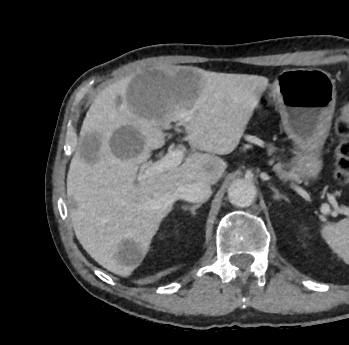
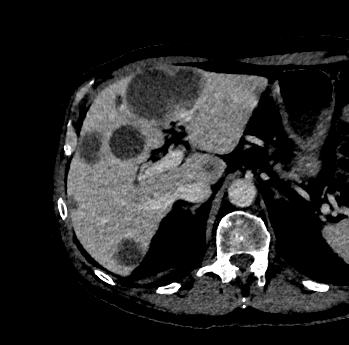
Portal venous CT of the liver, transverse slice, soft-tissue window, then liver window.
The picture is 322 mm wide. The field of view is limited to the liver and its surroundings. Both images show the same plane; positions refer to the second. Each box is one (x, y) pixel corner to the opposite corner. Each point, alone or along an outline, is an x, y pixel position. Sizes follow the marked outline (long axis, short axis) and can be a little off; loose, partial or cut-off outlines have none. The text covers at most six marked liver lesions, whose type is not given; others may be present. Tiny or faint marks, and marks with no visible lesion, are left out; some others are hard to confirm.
FINDINGS: This slice shows six marked areas, which belong to five liver lesions. (1) 84 x 57 mm hypoattenuating, poorly enhancing lesion in the liver, within (115, 63) to (203, 122). (2a) 34 x 32 mm rounded hypoattenuating part in the right liver lobe, within (109, 125) to (144, 159). (2b) 30 x 22 mm ovoid poorly enhancing, hypoattenuating part in the right lobe, within (78, 132) to (102, 164). (3) Rounded hypoattenuating, poorly enhancing lesion, 28 x 26 mm, in the right hepatic lobe, posteriorly, subcapsular, within (114, 239) to (143, 266). (4) Hypoattenuating focal lesion in the liver, at (212, 168). This slice passes near its lower end. (5) Hypoattenuating lesion, 9 mm, in the right lobe, within (69, 200) to (77, 208). Lesion 1 measures about 45 HU against about 105 HU in the liver around it.
Summary: Multiple liver lesions in both lobes, up to 8.4 cm here. All are hypoattenuating to the liver.